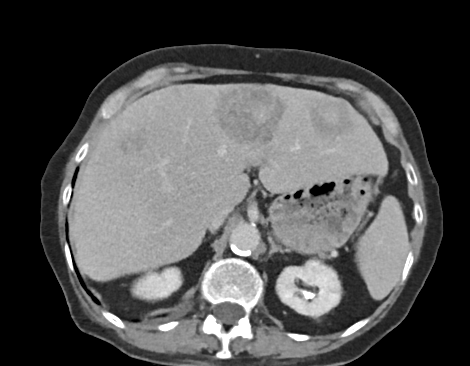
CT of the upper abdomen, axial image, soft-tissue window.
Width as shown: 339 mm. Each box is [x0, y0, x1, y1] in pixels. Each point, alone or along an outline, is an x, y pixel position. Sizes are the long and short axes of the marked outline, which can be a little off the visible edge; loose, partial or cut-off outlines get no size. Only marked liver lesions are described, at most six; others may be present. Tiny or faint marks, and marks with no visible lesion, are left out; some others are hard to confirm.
FINDINGS: Three marked liver lesions are seen on this slice. (1) 51 by 43 mm round hypoattenuating mass in the left hepatic lobe, outline 240,86 266,88 284,104 284,111 273,133 272,138 264,144 249,144 238,142 231,138 218,122 215,110 220,93 225,89. (2) Hypoattenuating mass, in the left lobe, at (327, 120). (3) Hypoattenuating lesion in the liver, at (132, 142). It is larger on the slices above. Lesion 1 measures about 75 HU against about 105 HU in the liver around it.
Summary: Three liver lesions on this slice. All are hypoattenuating to the liver.